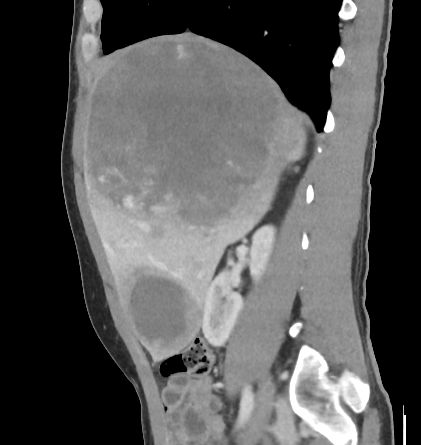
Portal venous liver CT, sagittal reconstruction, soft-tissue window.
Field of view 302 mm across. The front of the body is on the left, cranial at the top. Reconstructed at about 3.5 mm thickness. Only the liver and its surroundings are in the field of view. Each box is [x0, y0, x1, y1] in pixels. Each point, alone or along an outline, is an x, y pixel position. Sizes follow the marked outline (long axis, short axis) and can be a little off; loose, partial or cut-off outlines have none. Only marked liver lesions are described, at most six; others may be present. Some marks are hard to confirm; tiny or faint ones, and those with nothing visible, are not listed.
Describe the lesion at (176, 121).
Large hypoattenuating mass in the liver, subcapsular. Its attenuation is about 40 HU; the adjacent liver is about 95 HU. It enhances only in part, measuring from about 25 to 80 HU.
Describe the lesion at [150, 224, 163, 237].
Lesion in the liver, about 11 by 10 mm.
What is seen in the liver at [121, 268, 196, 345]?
Hypoattenuating lesion in the liver, about 62 by 46 mm.